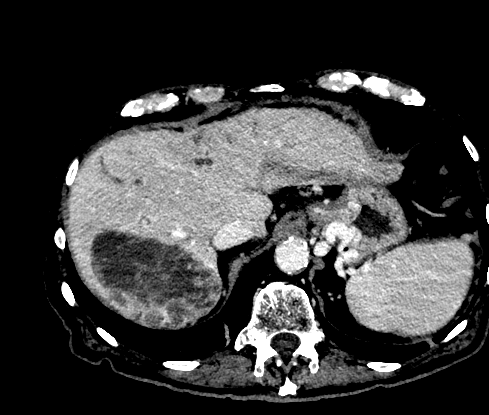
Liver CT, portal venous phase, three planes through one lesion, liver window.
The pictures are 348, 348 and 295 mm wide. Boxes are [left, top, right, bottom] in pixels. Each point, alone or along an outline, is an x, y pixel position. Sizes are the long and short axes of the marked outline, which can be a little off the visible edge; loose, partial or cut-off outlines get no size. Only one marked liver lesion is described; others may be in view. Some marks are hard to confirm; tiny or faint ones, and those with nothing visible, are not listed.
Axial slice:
There is a hypoattenuating lesion in the right hepatic lobe, measuring about 97 x 60 mm. Its attenuation is about 45 HU; the adjacent liver is about 105 HU. It enhances only in part, measuring from about 25 to 85 HU. Its outline runs through 107,231 180,247 214,273 219,282 218,294 210,304 195,311 179,324 173,323 166,316 158,326 146,324 139,315 139,307 131,302 116,300 110,290 102,285 93,270 93,242 99,234.
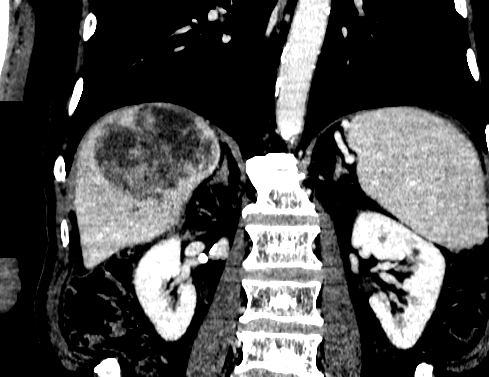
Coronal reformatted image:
87 x 69 mm. Its edge follows 148,104 175,105 189,111 197,126 214,142 216,154 213,164 207,171 190,172 187,178 179,181 177,186 164,190 158,199 138,200 104,178 95,161 94,148 104,125 109,122 130,125 139,108.
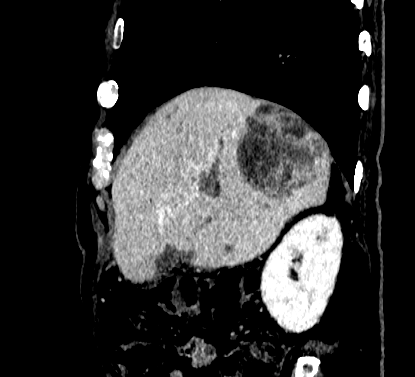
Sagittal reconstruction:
69 x 64 mm. Its edge follows 262,104 274,104 285,108 303,122 307,129 305,138 307,141 320,138 326,146 326,150 316,160 308,182 297,187 290,195 279,199 265,195 246,182 239,168 238,149 246,122.
IMPRESSION: The lesion has a longest axial diameter of 97 mm over all slices, spans 71 mm from top to bottom and holds about 160 mL.